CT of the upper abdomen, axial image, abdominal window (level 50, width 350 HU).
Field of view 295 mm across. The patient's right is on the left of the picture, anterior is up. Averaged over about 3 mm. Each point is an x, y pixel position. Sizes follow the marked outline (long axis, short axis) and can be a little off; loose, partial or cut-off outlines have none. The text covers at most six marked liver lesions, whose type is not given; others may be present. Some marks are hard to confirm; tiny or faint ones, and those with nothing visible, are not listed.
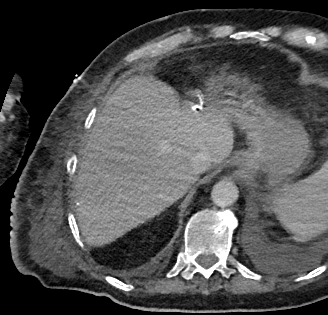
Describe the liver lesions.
No focal liver lesion is marked on this slice.